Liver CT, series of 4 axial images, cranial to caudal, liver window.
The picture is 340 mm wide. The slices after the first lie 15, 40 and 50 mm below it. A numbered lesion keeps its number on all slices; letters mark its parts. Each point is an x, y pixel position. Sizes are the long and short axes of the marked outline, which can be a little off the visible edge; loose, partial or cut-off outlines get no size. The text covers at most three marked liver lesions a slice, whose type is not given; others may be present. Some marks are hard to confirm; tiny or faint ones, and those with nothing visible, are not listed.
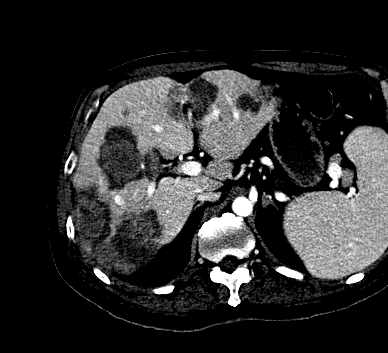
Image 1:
This slice shows five marked areas, which belong to two liver lesions. (1a) Large lobulated hypoattenuating part, in the right liver lobe, at (129, 236). (1b) Hypoattenuating part, 57 x 44 mm, in the right lobe, at (121, 160). (1c) Hypoattenuating part, mostly in the left hepatic lobe, at (199, 95). Part 1a measures about 60 HU against about 120 HU in the liver around it. It may consist of adjoining lesions.
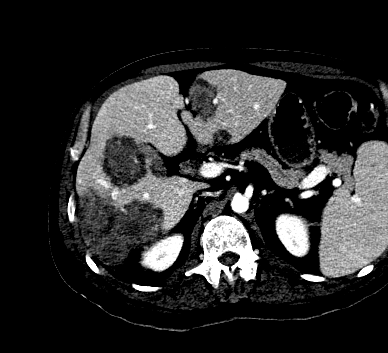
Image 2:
There are five marked areas on this slice; they are parts of three liver lesions. (1a) Large hypoattenuating part, in the right lobe, at (110, 231). (1b) 46 x 41 mm rounded hypoattenuating part in the right hepatic lobe, at (124, 161). (1c) 38 x 25 mm ovoid hypoattenuating part in the left hepatic lobe, subcapsular, at (202, 95). Part 1a measures about 65 HU against about 125 HU in the liver around it.
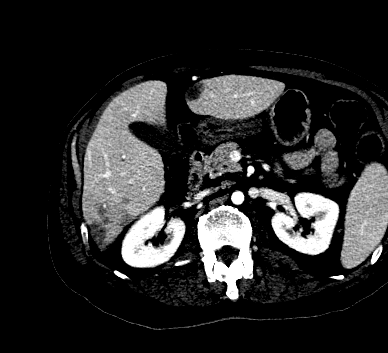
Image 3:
There are four marked areas on this slice; they are parts of three liver lesions. (1a) Hypoattenuating part, in the right hepatic lobe, at (99, 233). It is larger on the slices above. (2) 15 x 10 mm ovoid hypoattenuating focal lesion in the left lobe, subcapsular, at (192, 94). (1b) Hypoattenuating part, in the right hepatic lobe, at (101, 210). This slice passes near its lower end. Part 1a measures about 70 HU against about 115 HU in the liver around it.
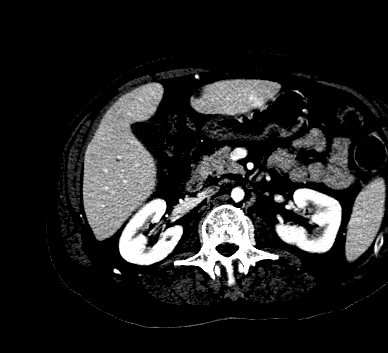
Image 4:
(2) There is a hypoattenuating lesion in the left lobe, abutting the liver capsule. This slice passes near its lower end. Position: (198, 93).
IMPRESSION: These slices show six marked liver lesions in both lobes.